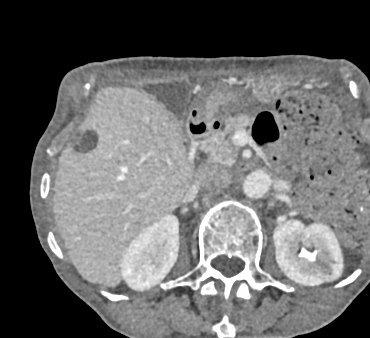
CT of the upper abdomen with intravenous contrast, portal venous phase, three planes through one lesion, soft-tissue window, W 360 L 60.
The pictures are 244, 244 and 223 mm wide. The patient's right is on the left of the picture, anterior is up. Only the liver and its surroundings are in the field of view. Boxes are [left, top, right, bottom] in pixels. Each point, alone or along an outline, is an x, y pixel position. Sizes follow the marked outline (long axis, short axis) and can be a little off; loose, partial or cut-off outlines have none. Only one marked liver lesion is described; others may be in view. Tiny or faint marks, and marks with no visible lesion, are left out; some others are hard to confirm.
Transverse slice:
Oval hypoattenuating focal lesion in the right hepatic lobe, about 19 x 14 mm. It measures about 35 HU against about 130 HU in the liver around it. Its margin is well defined. Position: [69, 130, 96, 152].
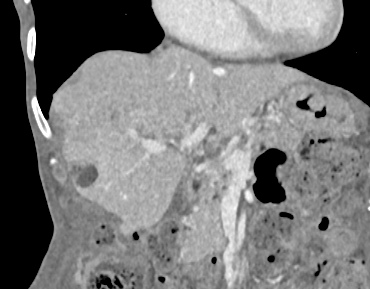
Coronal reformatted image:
19 x 16 mm. It lies within [69, 164, 96, 187].
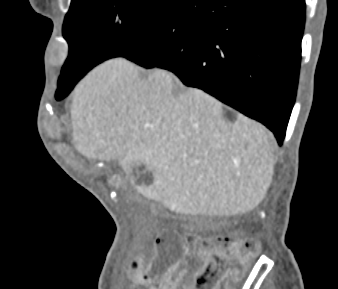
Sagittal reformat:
17 x 13 mm. It lies within [131, 164, 152, 185].
Summary: The lesion spans 18 mm transverse, 15 mm anteroposterior and 16 mm craniocaudal, volume about 2.3 mL.